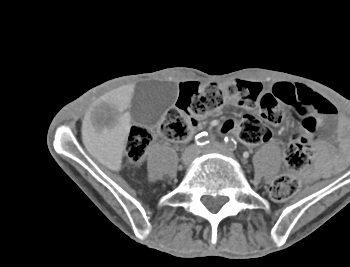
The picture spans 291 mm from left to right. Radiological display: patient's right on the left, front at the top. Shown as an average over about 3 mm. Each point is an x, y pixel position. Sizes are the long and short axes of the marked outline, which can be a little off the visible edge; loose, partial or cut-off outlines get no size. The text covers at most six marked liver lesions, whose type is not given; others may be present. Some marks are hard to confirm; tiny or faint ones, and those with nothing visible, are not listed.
Liver CT, axial slice, soft-tissue window.
Findings: A hypoattenuating lesion is seen in the right lobe; it measures about 2.8 x 2.5 cm on this slice. Its attenuation is about 45 HU; the adjacent liver is about 105 HU.
Impression: Hypoattenuating lesion in the right lobe, up to 2.8 cm here.